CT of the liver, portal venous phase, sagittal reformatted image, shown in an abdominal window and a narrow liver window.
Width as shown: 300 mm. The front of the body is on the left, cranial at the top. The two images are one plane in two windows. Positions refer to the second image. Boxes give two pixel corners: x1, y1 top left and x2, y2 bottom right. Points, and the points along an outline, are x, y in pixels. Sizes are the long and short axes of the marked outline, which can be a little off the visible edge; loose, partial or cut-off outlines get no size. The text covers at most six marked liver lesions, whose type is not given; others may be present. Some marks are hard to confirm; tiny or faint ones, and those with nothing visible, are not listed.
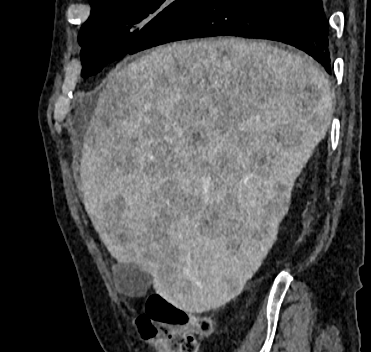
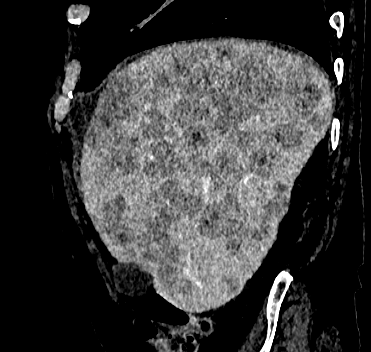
This plane shows at least five marked areas, which belong to at least three liver lesions. (1a) Large hypoattenuating part, in the right liver lobe, at (255, 92). (1b) Large lobulated hypoattenuating part in the right lobe, at (119, 149). (2) 16 by 13 mm hypoattenuating, poorly enhancing focal lesion in the right liver lobe, outline 223,46 231,47 234,51 234,56 231,58 225,58 224,60 219,60 217,57 216,49 218,47. (3) 14 by 11 mm hypoattenuating lesion in the right lobe, outline 233,277 239,278 241,282 239,291 236,293 231,292 229,290 228,285 229,279. (1c) Oval hypoattenuating part, 11 by 8 mm, in the right hepatic lobe, outline 159,75 163,75 166,79 166,82 161,87 157,86 157,79. Part 1a's attenuation is about 75 HU; the adjacent liver is about 95 HU. It may consist of adjoining lesions.